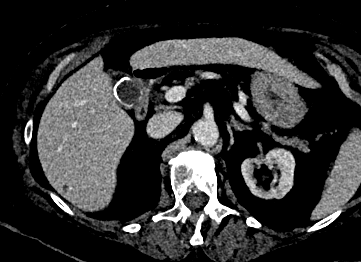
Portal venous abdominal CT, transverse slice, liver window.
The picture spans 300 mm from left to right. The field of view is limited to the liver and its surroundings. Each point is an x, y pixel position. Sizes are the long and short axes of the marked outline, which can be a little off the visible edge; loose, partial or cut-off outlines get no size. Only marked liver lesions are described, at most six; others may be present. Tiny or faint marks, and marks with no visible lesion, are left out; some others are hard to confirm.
On this image: A hypoattenuating focal lesion is seen in the right lobe, posteriorly; it measures about 6 by 4 mm on this slice. At this size it is too small to characterize. Location on the image: (65, 188).
Impression: Hypoattenuating focal lesion in the right lobe, up to 6 mm here.